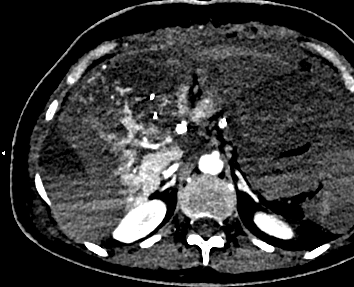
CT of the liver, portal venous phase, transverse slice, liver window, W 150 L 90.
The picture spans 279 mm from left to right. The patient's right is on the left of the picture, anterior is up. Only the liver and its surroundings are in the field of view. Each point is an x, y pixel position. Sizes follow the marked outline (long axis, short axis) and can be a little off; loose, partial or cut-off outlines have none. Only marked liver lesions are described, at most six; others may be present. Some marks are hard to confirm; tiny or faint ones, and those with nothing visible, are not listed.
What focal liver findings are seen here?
A large lobulated hypoattenuating lesion is seen mostly in the right hepatic lobe.
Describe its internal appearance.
It measures about 55 HU against about 120 HU in the liver around it. It is heterogeneous, ranging from about 25 to 85 HU. It may consist of adjoining lesions. It contains markedly hyperattenuating material (over 500 HU).
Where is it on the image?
Location on the image: (84, 177).